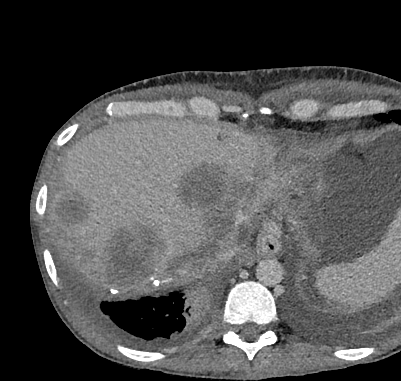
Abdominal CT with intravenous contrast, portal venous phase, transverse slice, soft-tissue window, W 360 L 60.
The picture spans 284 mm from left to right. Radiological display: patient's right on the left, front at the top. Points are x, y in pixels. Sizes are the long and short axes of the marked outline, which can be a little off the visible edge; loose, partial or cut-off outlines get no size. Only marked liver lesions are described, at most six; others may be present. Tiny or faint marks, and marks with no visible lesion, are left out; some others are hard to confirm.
There are four marked areas on this slice; they are parts of three liver lesions. (1a) Large hypoattenuating, poorly enhancing part in the liver, at (218, 193). (1b) 52 x 42 mm hypoattenuating, poorly enhancing part in the right hepatic lobe, posteriorly, at (131, 255). (2) Rounded poorly enhancing, hypoattenuating focal lesion, 26 x 23 mm, in the right liver lobe, at (72, 208). (3) Hypoattenuating lesion in the left liver lobe, at (220, 136). It is larger on the slices below. Part 1a's attenuation is about 45 HU; the adjacent liver is about 80 HU. It may consist of adjoining lesions.